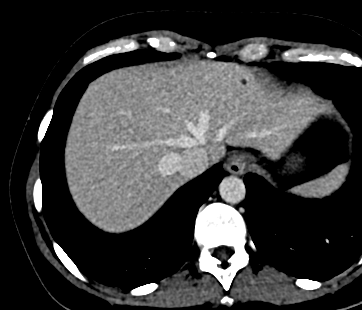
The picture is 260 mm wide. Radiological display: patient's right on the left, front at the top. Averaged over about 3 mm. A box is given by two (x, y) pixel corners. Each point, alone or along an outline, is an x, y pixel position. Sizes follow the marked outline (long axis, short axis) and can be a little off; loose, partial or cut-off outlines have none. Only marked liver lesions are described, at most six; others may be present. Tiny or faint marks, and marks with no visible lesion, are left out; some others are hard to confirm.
CT of the liver, portal venous phase, transverse slice, liver window, W 200 L 100.
On this image: This slice shows a hypoattenuating lesion in the left hepatic lobe, about 5 mm. It is too small to characterize. Position: (241, 79)-(246, 84).
Conclusion: Hypoattenuating lesion in the left hepatic lobe, up to 5 mm here.